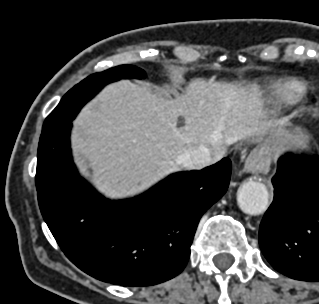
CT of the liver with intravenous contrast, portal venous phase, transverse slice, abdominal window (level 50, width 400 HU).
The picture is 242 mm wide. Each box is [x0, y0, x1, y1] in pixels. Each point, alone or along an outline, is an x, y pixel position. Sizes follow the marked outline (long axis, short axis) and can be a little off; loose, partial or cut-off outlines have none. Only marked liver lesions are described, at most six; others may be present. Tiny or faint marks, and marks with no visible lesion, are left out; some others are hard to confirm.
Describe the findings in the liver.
This slice shows an oval hypoattenuating focal lesion in the liver, about 10 x 7 mm.
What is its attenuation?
It is hypoattenuating to the liver parenchyma by about 115 HU (-5 versus 110 HU). It is well circumscribed.
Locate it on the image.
Its outline runs through 179,116 182,116 185,122 185,124 181,127 177,127 176,125 177,118.